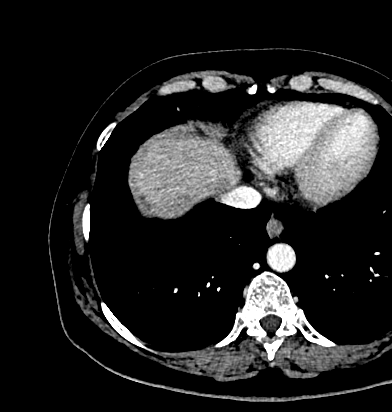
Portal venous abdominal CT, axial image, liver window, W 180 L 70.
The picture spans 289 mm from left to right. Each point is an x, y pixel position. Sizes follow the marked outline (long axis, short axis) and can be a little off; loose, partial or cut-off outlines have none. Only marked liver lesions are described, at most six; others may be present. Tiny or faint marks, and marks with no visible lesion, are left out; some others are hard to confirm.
FINDINGS: There is a hypoattenuating lesion in the liver. It is larger on the slices below. It measures about 70 HU against about 90 HU in the liver around it. It lies at (224, 186).
IMPRESSION: Hypoattenuating lesion in the liver.